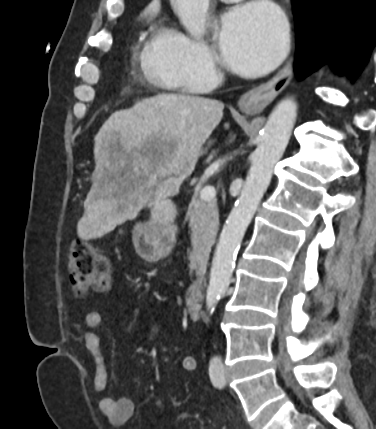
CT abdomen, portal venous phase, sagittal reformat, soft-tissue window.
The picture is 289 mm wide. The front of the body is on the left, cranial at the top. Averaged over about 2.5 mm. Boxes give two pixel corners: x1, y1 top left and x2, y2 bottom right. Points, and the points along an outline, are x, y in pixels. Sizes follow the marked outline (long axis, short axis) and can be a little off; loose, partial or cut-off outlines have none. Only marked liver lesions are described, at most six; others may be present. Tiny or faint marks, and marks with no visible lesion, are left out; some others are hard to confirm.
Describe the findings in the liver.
There is a lobulated hypoattenuating mass in the left lobe, measuring about 8.4 x 6.2 cm overall.
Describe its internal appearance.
It is hypoattenuating to the liver parenchyma by about 45 HU (55 versus 100 HU). It is partially enhancing, ranging from about 30 to 85 HU. It could be a cluster of lesions or two adjacent lesions that have merged.
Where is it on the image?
Position: x1=88 y1=127 x2=177 y2=219.